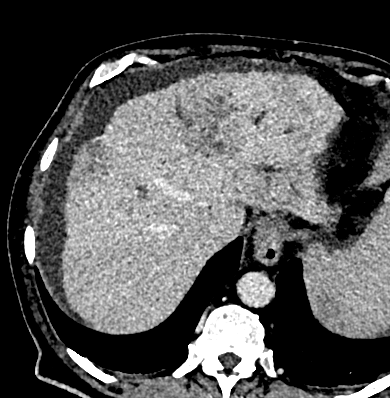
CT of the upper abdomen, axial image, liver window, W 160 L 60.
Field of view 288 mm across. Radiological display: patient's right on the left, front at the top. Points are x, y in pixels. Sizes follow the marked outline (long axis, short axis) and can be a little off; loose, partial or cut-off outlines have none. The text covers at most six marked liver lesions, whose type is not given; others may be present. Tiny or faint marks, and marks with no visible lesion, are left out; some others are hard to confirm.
Findings: Two marked liver lesions are seen on this slice. (1) Hypoattenuating lesion in the left liver lobe, at (204, 120). (2) Hypoattenuating lesion, mainly in the right lobe, at (94, 166). Lesion 1's attenuation is about 65 HU; the adjacent liver is about 85 HU.
IMPRESSION: Two liver lesions in both lobes on this slice.